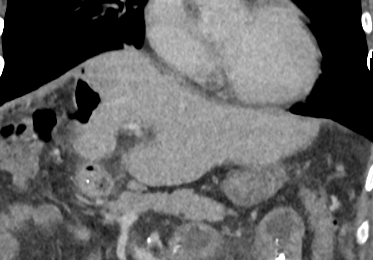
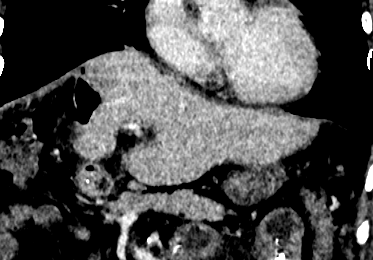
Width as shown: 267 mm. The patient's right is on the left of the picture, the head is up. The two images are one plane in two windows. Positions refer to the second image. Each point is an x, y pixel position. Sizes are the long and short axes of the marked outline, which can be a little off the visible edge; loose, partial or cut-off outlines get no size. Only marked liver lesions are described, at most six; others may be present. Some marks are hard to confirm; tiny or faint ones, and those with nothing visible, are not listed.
CT of the upper abdomen, coronal reformatted image, shown in an abdominal window and a narrow liver window.
FINDINGS: No focal liver lesion is marked on this plane.